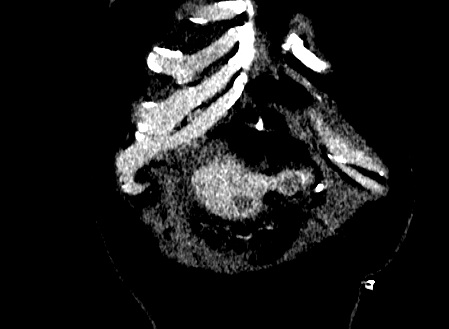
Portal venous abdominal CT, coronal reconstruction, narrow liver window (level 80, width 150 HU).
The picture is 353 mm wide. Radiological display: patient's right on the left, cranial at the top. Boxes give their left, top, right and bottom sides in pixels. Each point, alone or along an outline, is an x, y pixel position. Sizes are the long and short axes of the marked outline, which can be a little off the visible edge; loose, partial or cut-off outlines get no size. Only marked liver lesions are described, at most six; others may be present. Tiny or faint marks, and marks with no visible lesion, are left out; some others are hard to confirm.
- Findings: This plane shows at least two marked liver lesions. (1) 1.8 x 1.7 cm rounded poorly enhancing, hypoattenuating lesion in the left hepatic lobe, outline (287, 173) (298, 174) (301, 178) (302, 187) (301, 190) (296, 194) (287, 194) (283, 189) (282, 182) (283, 178). (2) 1.6 x 1.3 cm hypoattenuating, poorly enhancing lesion in the left hepatic lobe, outline (238, 194) (245, 195) (251, 200) (251, 205) (249, 208) (239, 210) (236, 207) (232, 199) (233, 196).
- Appearance: Lesion 1's attenuation is about 60 HU; the adjacent liver is about 115 HU.
- Impression: Multiple liver lesions in the left lobe, up to 1.8 cm here.